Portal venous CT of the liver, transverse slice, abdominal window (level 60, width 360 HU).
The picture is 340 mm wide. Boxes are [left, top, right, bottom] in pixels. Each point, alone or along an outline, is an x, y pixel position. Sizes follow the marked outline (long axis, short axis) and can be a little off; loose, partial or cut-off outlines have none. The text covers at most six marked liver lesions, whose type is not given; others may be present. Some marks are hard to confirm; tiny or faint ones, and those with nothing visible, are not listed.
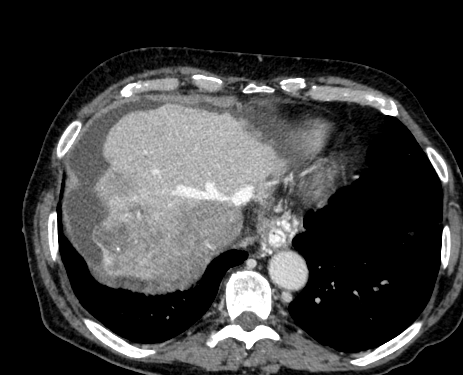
{"findings": "Two focal liver lesions are marked on this slice. (1) Large hypoattenuating lesion mainly in the right lobe, at (151, 243). (2) Ovoid hypoattenuating lesion in the right lobe, at (115, 184). It is larger on the slices below.", "appearance": "Lesion 1 measures about 90 HU against about 115 HU in the liver around it. It shows heterogeneous contrast enhancement, from about 60 to 120 HU.", "impression": "Multiple liver lesions in the right lobe."}